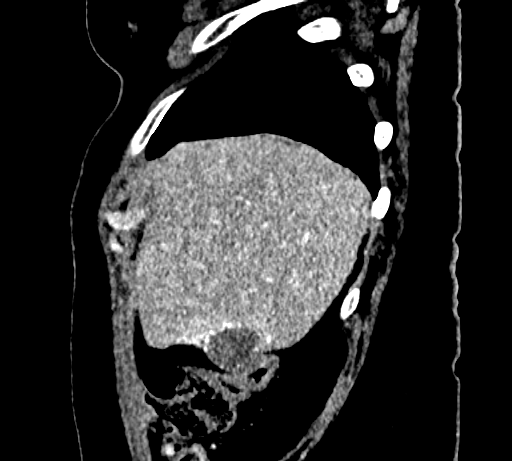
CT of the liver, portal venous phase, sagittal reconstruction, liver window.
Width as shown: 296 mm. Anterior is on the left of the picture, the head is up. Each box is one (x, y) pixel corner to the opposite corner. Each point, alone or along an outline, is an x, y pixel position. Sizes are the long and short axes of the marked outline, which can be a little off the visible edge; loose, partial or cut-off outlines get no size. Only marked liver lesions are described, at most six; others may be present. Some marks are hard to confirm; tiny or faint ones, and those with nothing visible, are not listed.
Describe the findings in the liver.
A rounded hypoattenuating, poorly enhancing lesion is seen in the right liver lobe; it measures about 28 by 26 mm on this plane.
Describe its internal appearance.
Its attenuation is about 40 HU; the adjacent liver is about 80 HU.
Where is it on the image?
Its bounding box is (212, 328) to (255, 367).